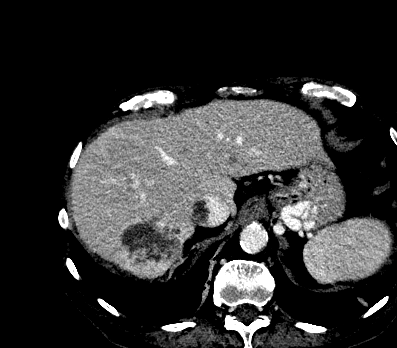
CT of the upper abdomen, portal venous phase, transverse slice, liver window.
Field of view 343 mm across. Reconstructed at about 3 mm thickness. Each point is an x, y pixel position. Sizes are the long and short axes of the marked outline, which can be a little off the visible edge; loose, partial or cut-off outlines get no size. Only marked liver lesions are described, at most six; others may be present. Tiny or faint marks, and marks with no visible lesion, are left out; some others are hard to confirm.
{"findings": "One marked liver lesion appears as two separate parts on this slice. (1a) Ovoid poorly enhancing, hypoattenuating part, 5.1 x 3.5 cm, in the right hepatic lobe, posteriorly, at (145, 241). (1b) 1.8 x 1.2 cm hypoattenuating, poorly enhancing part in the liver, at (200, 211).", "appearance": "Part 1a is hypoattenuating to the liver parenchyma by about 55 HU (60 versus 115 HU)."}